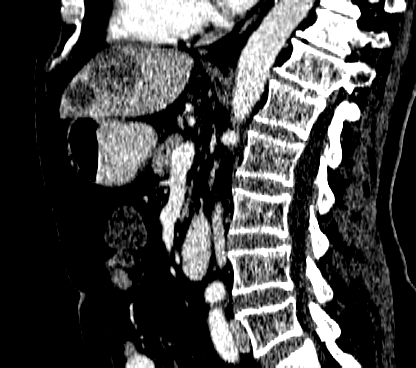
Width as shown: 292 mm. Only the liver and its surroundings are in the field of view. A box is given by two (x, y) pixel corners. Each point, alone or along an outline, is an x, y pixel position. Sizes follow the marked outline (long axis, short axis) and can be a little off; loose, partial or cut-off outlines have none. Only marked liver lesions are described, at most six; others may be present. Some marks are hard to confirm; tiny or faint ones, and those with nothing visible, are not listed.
Portal venous CT of the liver, sagittal reformat, narrow liver window (level 100, width 160 HU).
Lobulated hypoattenuating lesion in the left hepatic lobe, about 5.7 x 3.6 cm overall. It is hypoattenuating to the liver parenchyma by about 40 HU (65 versus 105 HU). It could be a cluster of lesions or two adjacent lesions that have merged. Its outline runs through (112, 46) (124, 48) (125, 51) (131, 53) (136, 58) (141, 70) (141, 76) (137, 84) (125, 96) (115, 96) (114, 93) (101, 91) (88, 108) (76, 108) (75, 105) (71, 105) (67, 101) (66, 96) (69, 87) (74, 82) (88, 80) (90, 65) (96, 53).